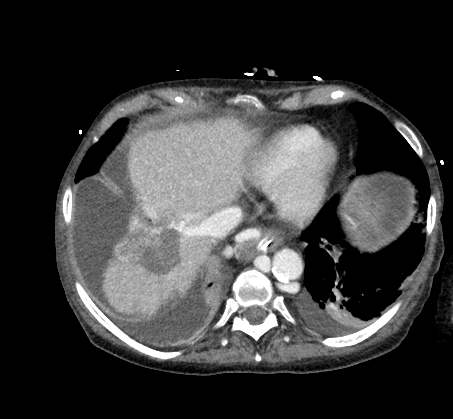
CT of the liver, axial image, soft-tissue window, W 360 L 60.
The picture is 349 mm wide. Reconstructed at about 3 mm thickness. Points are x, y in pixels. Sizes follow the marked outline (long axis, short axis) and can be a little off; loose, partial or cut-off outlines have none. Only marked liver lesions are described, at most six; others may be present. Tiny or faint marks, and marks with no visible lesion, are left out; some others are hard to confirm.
On this image: Hypoattenuating mass in the right liver lobe, about 51 by 33 mm. Its attenuation is about 65 HU; the adjacent liver is about 115 HU. It is heterogeneous, ranging from about 40 to 100 HU.
Summary: Hypoattenuating mass in the right liver lobe, 5.1 cm on this slice.